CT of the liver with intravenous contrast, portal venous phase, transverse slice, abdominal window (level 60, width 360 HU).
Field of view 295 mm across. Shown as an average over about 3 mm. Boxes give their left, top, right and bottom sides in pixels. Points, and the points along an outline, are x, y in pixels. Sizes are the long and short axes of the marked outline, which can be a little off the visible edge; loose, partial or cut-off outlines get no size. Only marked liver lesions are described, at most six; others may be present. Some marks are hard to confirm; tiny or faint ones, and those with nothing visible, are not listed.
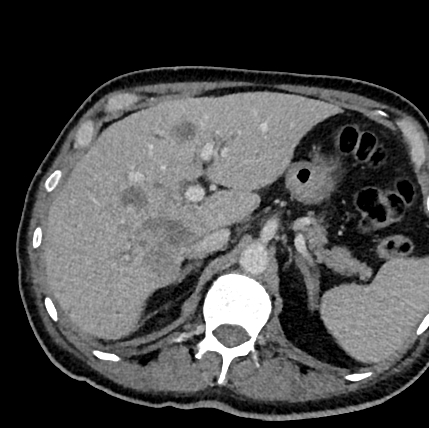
{"findings": "Three focal liver lesions are marked on this slice. (1) Hypoattenuating lesion mainly in the right lobe, at (162, 238). (2) 2.0 x 1.6 cm poorly enhancing, hypoattenuating lesion mainly in the right lobe, within left=120, top=186, right=147, bottom=210. (3) Poorly enhancing, hypoattenuating lesion, 1.8 x 1.5 cm, in the liver, within left=171, top=120, right=195, bottom=142.", "appearance": "Lesion 1's attenuation is about 65 HU; the adjacent liver is about 90 HU.", "impression": "Three liver lesions on this slice. All are hypoattenuating to the liver."}